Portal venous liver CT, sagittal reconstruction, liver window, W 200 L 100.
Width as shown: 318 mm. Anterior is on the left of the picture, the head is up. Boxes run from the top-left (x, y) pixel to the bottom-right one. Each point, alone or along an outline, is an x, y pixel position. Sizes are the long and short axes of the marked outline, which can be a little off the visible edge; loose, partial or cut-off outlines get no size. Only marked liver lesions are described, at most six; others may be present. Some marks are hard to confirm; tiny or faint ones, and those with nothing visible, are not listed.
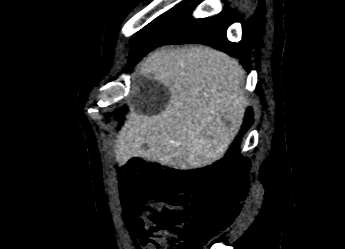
On this image: This plane shows at least two marked liver lesions. (1) 4.3 x 3.7 cm round hypoattenuating, poorly enhancing lesion in the right hepatic lobe, within (128, 73) to (170, 115). (2) Hypoattenuating lesion, 0.7 cm, in the right hepatic lobe, within (142, 144) to (148, 149). Lesion 2 is too small to characterize. Lesion 1's attenuation is about 55 HU; the adjacent liver is about 110 HU.
Conclusion: Multiple liver lesions in the right lobe, up to 4.3 cm here.